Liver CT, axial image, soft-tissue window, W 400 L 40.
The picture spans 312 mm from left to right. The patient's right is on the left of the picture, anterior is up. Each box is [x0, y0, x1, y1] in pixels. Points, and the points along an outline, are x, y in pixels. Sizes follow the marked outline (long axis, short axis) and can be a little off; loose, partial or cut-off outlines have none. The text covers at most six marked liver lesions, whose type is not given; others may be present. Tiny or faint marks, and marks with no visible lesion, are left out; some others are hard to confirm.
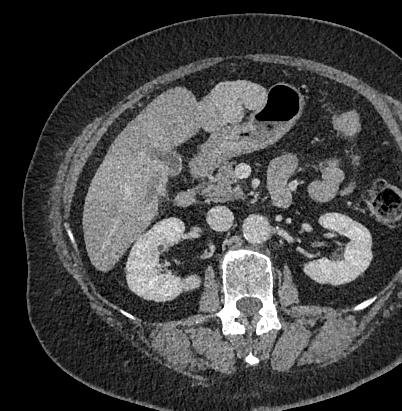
This slice shows a hypoattenuating lesion in the right liver lobe. It is larger on the slices above. It measures about 35 HU against about 75 HU in the liver around it. It lies at (151, 194).